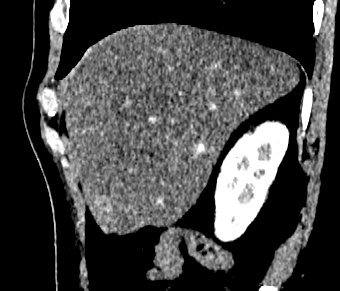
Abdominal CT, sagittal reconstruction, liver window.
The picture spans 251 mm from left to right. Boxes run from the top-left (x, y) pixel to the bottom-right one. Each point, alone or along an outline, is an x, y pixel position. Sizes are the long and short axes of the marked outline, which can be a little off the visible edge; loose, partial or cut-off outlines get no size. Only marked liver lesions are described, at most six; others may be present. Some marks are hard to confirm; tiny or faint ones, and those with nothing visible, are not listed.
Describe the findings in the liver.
There is a focal lesion in the right hepatic lobe.
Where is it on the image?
Position: (102, 203).